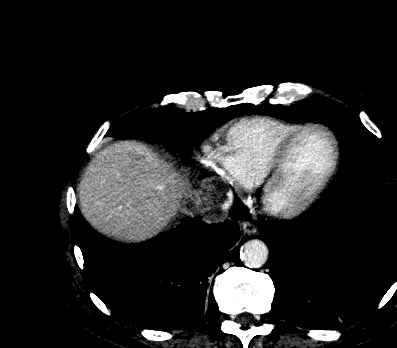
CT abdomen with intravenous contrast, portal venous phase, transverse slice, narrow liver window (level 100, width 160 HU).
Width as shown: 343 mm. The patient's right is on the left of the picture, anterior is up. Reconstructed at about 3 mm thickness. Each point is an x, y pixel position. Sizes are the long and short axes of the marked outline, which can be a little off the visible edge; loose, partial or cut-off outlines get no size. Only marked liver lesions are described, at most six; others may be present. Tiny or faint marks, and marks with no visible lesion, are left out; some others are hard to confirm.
{"findings": "Poorly enhancing, hypoattenuating mass lesion in the liver. It is larger on the slices below.", "appearance": "It is hypoattenuating to the liver parenchyma by about 50 HU (60 versus 110 HU).", "position": "(207, 202).", "impression": "Poorly enhancing, hypoattenuating mass lesion in the liver on this slice."}